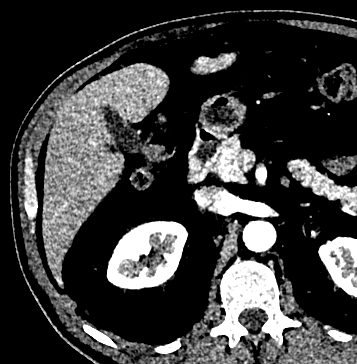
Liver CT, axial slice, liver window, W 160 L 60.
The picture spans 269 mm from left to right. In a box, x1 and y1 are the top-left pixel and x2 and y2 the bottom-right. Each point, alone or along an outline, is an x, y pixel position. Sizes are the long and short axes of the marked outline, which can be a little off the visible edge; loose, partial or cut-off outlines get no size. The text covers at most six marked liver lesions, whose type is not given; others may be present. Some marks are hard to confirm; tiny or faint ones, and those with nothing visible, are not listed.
{"findings": "This slice shows a hypoattenuating lesion in the right liver lobe.", "appearance": "It is hypoattenuating to the liver parenchyma by about 75 HU (0 versus 75 HU). It is well defined.", "position": "It lies at (110, 148).", "impression": "Hypoattenuating lesion in the right liver lobe."}